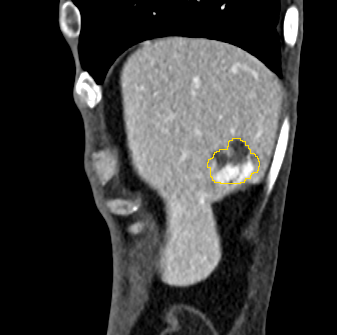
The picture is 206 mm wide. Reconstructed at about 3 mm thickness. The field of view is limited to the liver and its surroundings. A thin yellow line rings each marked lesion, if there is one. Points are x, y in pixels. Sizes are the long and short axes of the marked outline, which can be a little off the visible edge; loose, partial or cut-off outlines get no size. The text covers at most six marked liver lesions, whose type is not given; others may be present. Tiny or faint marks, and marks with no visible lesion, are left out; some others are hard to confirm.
CT of the upper abdomen with intravenous contrast, portal venous phase, sagittal reformat, liver window.
Findings: There is a round mass lesion with heterogeneous contrast enhancement in the right lobe, posteriorly, measuring about 31 x 27 mm. Its values run from about 50 to 200 HU.
IMPRESSION: Round mass lesion with heterogeneous contrast enhancement in the right lobe, up to 3.1 cm here.